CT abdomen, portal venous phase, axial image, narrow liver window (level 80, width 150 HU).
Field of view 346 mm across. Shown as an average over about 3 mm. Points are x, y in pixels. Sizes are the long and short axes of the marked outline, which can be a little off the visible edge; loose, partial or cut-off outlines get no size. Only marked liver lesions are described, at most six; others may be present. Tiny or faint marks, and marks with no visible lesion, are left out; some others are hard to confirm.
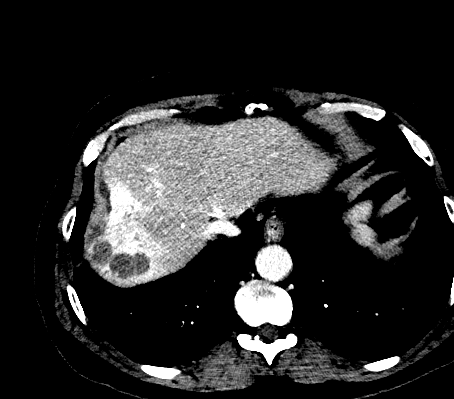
Findings: There is a lobulated hypoattenuating mass in the right hepatic lobe, toward the back. It is hypoattenuating to the liver parenchyma by about 65 HU (60 versus 125 HU). It could be a cluster of lesions or two adjacent lesions that have merged. It lies at (124, 267).
Impression: Lobulated hypoattenuating mass in the right hepatic lobe on this slice.